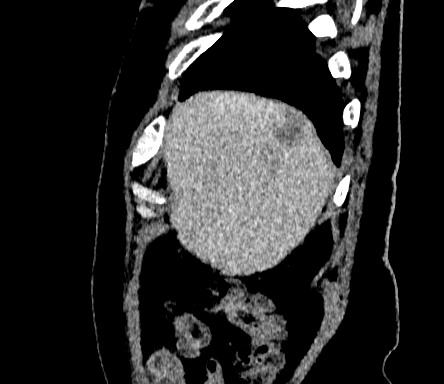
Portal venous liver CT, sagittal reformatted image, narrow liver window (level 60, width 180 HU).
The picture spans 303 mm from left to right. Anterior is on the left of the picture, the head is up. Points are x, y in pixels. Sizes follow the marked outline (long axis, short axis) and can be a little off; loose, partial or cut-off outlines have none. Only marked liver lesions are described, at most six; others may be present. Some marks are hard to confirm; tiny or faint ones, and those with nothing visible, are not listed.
- Findings: A hypoattenuating lesion is seen in the right liver lobe, toward the back, abutting the liver capsule; it measures about 25 x 20 mm on this plane.
- Appearance: It is hypoattenuating to the liver parenchyma by about 25 HU (60 versus 85 HU).
- Impression: Hypoattenuating lesion in the right liver lobe, 2.5 cm on this plane.